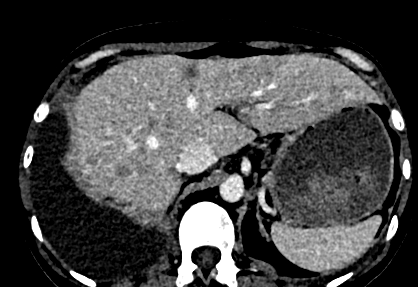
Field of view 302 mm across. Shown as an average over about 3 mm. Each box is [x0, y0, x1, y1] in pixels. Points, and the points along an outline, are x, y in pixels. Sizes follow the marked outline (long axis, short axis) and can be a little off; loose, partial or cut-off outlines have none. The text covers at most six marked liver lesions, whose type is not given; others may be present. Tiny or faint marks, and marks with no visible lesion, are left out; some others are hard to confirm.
Liver CT with intravenous contrast, portal venous phase, axial slice, liver window, W 160 L 90.
Two marked liver lesions are seen on this slice. (1) Rounded hypoattenuating lesion, 13 x 12 mm, in the left lobe, within [182, 62, 198, 78]. (2) Hypoattenuating lesion, 10 x 8 mm, in the right liver lobe, within [117, 166, 130, 176]. Lesion 1's attenuation is about 65 HU; the adjacent liver is about 105 HU.